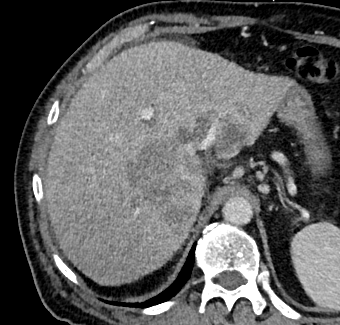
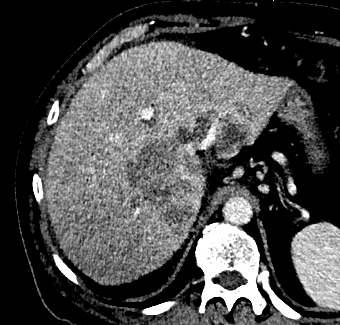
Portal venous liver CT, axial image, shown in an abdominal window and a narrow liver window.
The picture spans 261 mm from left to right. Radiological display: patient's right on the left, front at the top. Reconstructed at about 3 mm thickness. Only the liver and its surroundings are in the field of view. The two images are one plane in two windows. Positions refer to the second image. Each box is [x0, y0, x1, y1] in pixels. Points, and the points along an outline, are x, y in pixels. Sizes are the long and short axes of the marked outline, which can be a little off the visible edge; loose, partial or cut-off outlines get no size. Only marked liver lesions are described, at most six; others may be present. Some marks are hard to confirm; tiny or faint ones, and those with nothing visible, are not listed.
Description: Large hypoattenuating lesion in the liver. It measures about 65 HU against about 95 HU in the liver around it. It is partially enhancing, ranging from about 30 to 115 HU. It could be a cluster of lesions or two adjacent lesions that have merged. Location on the image: (159, 171).
Summary: Large hypoattenuating lesion in the liver.